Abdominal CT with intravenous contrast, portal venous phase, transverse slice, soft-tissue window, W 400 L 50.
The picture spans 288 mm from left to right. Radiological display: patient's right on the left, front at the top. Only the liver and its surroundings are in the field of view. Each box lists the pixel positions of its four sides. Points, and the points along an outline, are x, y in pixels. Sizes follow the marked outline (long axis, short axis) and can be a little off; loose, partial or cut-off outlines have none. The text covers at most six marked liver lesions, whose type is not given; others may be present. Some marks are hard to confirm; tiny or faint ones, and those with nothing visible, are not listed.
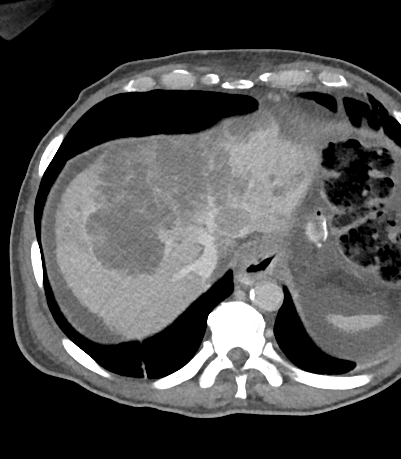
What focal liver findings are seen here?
This slice shows at least three marked areas that join into one lesion outside it. (1a) Lobulated hypoattenuating part, 130 x 95 mm overall, in the liver, within left=86, top=135, right=261, bottom=274. (1b) Poorly enhancing, hypoattenuating part, 33 x 16 mm, in the left lobe, abutting the liver capsule, outline (258, 114) (264, 114) (268, 117) (270, 121) (268, 127) (255, 130) (244, 140) (234, 139) (227, 134) (226, 128) (229, 123). (1c) Hypoattenuating part in the left lobe, at (282, 185).
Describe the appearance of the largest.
Part 1a measures about 50 HU against about 105 HU in the liver around it. It is partially enhancing, ranging from about 30 to 85 HU. It may consist of adjoining lesions.